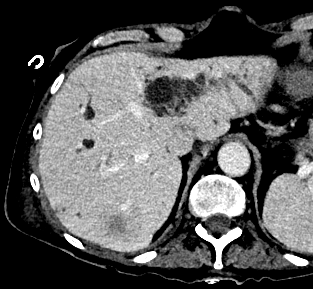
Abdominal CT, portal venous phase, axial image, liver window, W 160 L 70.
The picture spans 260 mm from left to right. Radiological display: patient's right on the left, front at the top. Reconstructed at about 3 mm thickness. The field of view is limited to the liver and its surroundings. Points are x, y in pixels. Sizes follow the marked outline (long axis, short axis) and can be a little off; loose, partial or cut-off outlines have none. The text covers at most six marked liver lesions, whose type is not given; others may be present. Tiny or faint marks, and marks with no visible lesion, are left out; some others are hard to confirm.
On this image: At least three marked liver lesions are seen on this slice. (1) Hypoattenuating mass lesion in the liver, at (164, 93). (2) Round hypoattenuating lesion, 1.0 x 0.9 cm, in the right hepatic lobe, at (88, 143). (3) Hypoattenuating lesion, in the right liver lobe, posteriorly, at (116, 224). It is larger on the slices above. Lesion 1 is hypoattenuating to the liver parenchyma by about 75 HU (25 versus 100 HU). It enhances only in part, measuring from about 5 to 60 HU.
Summary: Multiple liver lesions. All are hypoattenuating to the liver.